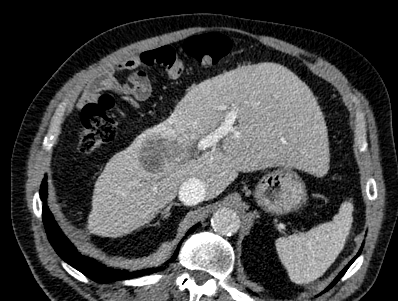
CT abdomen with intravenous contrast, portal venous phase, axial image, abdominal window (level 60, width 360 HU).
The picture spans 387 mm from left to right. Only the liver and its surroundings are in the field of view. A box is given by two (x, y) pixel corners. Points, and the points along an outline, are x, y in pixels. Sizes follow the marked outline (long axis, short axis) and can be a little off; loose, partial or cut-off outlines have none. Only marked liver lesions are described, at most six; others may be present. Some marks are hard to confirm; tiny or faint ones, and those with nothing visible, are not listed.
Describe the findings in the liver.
Hypoattenuating, poorly enhancing mass in the liver, about 44 by 33 mm.
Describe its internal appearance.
Its attenuation is about 55 HU; the adjacent liver is about 110 HU. Its margin is well defined.
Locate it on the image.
Its outline runs through (154, 135) (169, 140) (176, 140) (181, 144) (182, 151) (178, 156) (167, 160) (160, 170) (155, 172) (151, 172) (144, 169) (141, 165) (139, 160) (139, 152) (146, 139).